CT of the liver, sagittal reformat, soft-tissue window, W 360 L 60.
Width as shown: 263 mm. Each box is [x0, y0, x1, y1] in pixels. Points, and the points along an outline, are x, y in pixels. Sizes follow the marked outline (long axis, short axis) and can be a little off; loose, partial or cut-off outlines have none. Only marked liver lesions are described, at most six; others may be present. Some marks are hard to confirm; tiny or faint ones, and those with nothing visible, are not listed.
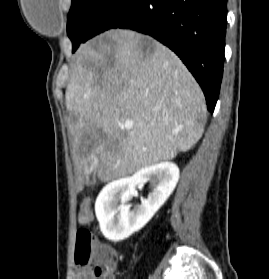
This plane shows at least five marked areas, which belong to at least two liver lesions. (1a) Large hypoattenuating part mainly in the right lobe, at (111, 79). (1b) Lobulated hypoattenuating part mainly in the right lobe, at (93, 140). (1c) Hypoattenuating part, in the right lobe, abutting the liver capsule, at (144, 48). (2) 14 x 10 mm hypoattenuating lesion in the right liver lobe, posteriorly, subcapsular, within [195, 113, 205, 124]. (1d) Rounded hypoattenuating part, 13 x 11 mm, in the liver, within [70, 115, 79, 126]. Part 1a measures about 80 HU against about 105 HU in the liver around it. It may consist of adjoining lesions.